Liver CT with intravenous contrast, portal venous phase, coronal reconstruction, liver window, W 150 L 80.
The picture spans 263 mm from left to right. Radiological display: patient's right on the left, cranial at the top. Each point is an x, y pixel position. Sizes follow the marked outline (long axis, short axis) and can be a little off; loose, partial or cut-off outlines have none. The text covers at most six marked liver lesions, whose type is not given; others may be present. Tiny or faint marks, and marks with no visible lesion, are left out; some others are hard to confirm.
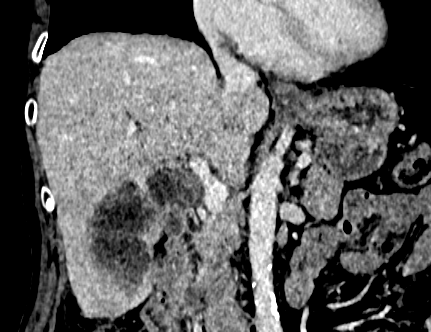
On this image: A large hypoattenuating mass is seen in the right lobe. It is hypoattenuating to the liver parenchyma by about 50 HU (45 versus 95 HU). It enhances only in part, measuring from about 20 to 80 HU. It may consist of adjoining lesions. It lies at (122, 221).
Impression: Large hypoattenuating mass in the right lobe.